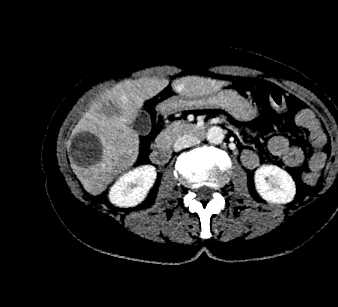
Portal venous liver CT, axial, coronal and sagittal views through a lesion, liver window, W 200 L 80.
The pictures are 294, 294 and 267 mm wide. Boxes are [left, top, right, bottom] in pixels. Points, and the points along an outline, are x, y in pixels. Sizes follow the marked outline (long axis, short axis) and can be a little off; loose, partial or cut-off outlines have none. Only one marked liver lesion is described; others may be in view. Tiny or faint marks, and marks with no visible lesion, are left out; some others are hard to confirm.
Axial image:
A hypoattenuating mass is seen in the right liver lobe; it measures about 32 by 30 mm on this slice. Its attenuation is about 35 HU; the adjacent liver is about 100 HU. Its margin is well defined. Location on the image: [70, 131, 102, 167].
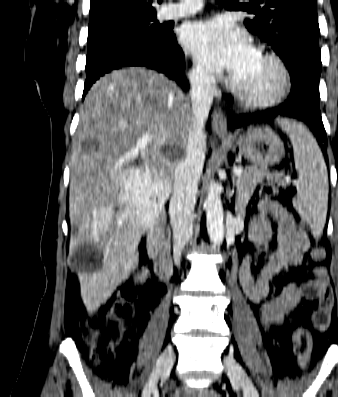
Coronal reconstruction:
31 by 30 mm. Position: [70, 242, 103, 275].
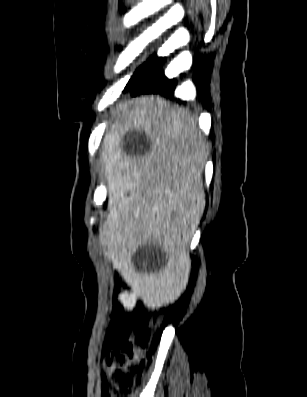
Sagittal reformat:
32 by 30 mm. Location on the image: [131, 242, 167, 275].
Summary: The lesion is 3.0 x 3.2 x 3.0 cm in extent (transverse x anteroposterior x craniocaudal), about 14 mL.